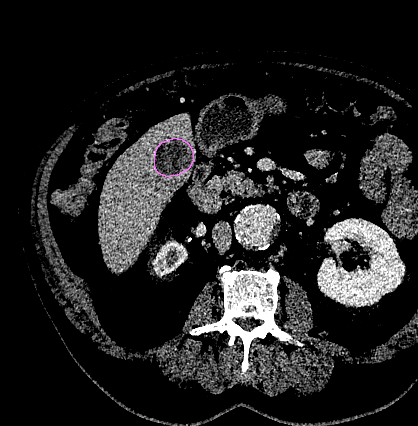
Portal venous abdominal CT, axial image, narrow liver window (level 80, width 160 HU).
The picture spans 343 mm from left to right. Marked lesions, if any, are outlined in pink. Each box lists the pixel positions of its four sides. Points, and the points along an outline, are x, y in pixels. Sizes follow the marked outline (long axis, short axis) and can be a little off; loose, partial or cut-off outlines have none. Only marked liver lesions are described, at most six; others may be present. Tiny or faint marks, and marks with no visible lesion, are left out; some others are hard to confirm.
FINDINGS: Round hypoattenuating, poorly enhancing lesion in the liver, about 3.3 x 2.9 cm. It is hypoattenuating to the liver parenchyma by about 45 HU (35 versus 80 HU).
IMPRESSION: Round hypoattenuating, poorly enhancing lesion in the liver, 3.3 cm on this slice.